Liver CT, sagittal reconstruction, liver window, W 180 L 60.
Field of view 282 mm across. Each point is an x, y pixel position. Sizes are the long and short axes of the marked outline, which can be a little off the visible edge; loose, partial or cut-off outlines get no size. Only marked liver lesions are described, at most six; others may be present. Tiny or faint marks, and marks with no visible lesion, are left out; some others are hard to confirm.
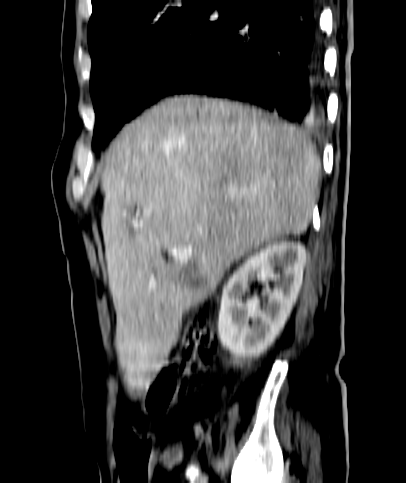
Findings: A hypoattenuating lesion is seen in the right lobe; it measures about 2.2 x 2.0 cm on this plane. It measures about 50 HU against about 80 HU in the liver around it.
IMPRESSION: Hypoattenuating lesion in the right lobe, up to 2.2 cm here.